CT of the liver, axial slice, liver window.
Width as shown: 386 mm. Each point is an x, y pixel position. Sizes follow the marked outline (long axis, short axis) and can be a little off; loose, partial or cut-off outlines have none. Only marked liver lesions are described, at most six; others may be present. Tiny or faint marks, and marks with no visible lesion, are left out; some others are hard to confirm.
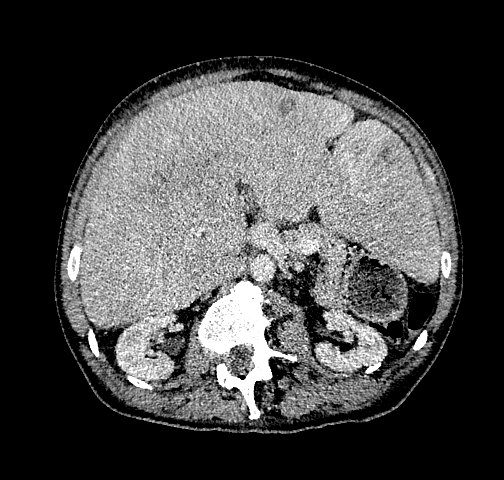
On this image: This slice shows at least two marked liver lesions. (1) Rounded hypoattenuating focal lesion, 15 x 13 mm, in the left lobe, at (287, 106). (2) Slightly hypoattenuating focal lesion in the left hepatic lobe, at (356, 148). Lesion 1 measures about 45 HU against about 70 HU in the liver around it.
Summary: Multiple liver lesions in the left lobe.